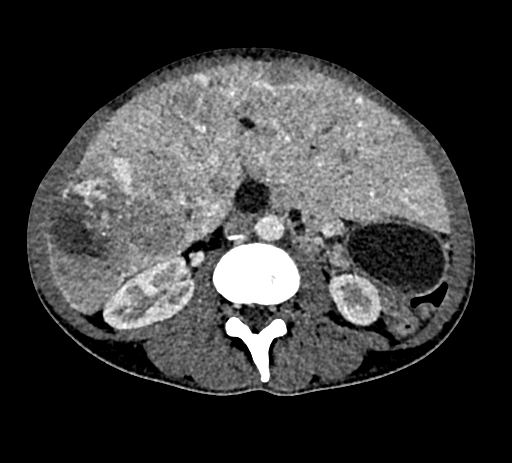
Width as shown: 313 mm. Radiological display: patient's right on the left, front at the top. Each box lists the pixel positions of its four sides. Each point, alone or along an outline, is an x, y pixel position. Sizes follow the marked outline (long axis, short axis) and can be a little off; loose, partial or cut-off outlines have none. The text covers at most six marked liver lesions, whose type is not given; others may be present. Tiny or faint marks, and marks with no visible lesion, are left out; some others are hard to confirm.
Portal venous abdominal CT, axial slice, liver window, W 200 L 90.
- Findings: At least four marked liver lesions are seen on this slice. (1) Large hypoattenuating mass lesion in the right lobe, at (88, 223). (2) Hypoattenuating lesion, in the left lobe, at (279, 73). (3) Hypoattenuating focal lesion in the liver, at (220, 186). (4) Hypoattenuating lesion, 5 mm, in the left liver lobe, within left=341, top=153, right=346, bottom=160. At this size, lesion 4 is too small to characterize.
- Appearance: Lesion 1 is hypoattenuating to the liver parenchyma by about 20 HU (75 versus 95 HU). It enhances only in part, measuring from about 30 to 115 HU.
- Impression: Multiple liver lesions in both lobes. All are hypoattenuating to the liver.